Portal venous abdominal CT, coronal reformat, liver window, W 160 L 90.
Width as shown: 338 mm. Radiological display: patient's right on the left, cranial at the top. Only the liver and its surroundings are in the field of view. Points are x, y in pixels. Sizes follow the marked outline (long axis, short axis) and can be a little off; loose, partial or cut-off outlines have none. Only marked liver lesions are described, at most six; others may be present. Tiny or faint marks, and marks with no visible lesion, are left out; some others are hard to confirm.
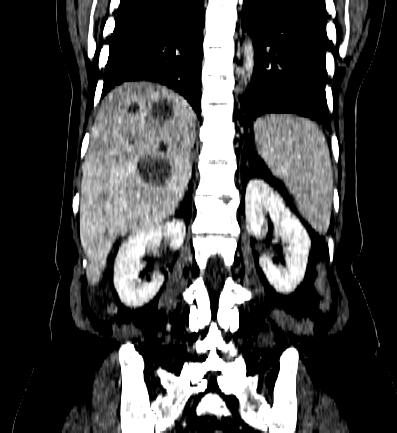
FINDINGS: This plane shows three marked liver lesions. (1) Lobulated poorly enhancing, hypoattenuating lesion in the right liver lobe, 4.0 x 3.0 cm overall, at (155, 169). (2) Round hypoattenuating, poorly enhancing lesion, 2.2 x 2.0 cm, mainly in the right lobe, at (162, 110). (3) 1.1 x 0.8 cm hypoattenuating lesion in the right hepatic lobe, at (134, 107). Lesion 1's attenuation is about 50 HU; the adjacent liver is about 105 HU. It may consist of adjoining lesions. It is well circumscribed.
IMPRESSION: Three liver lesions in the right lobe, the largest 4.0 cm on this plane. All are hypoattenuating to the liver.